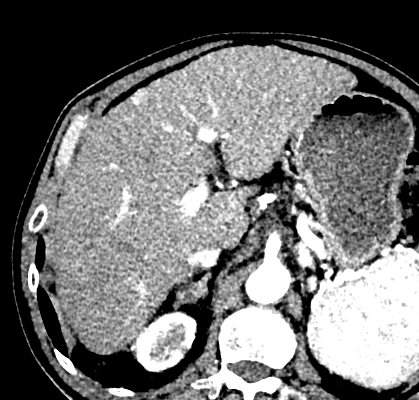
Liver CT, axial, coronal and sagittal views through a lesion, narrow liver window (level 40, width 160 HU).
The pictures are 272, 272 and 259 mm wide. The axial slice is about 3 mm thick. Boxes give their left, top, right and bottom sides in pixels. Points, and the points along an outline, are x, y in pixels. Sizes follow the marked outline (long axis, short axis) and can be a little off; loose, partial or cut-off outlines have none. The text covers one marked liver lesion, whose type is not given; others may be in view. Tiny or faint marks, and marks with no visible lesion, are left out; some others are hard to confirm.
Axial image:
There is a hyperattenuating lesion in the liver, measuring about 13 by 8 mm. It is hyperattenuating to the liver parenchyma by about 40 HU (100 versus 60 HU). Its outline runs through (140, 89) (145, 89) (148, 94) (143, 101) (135, 104) (131, 101) (131, 96).
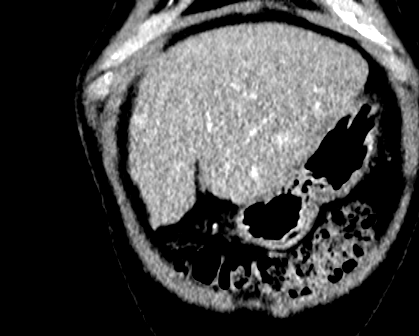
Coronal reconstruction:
12 by 10 mm. Outline: (134, 113) (147, 113) (147, 125) (133, 124) (131, 116).
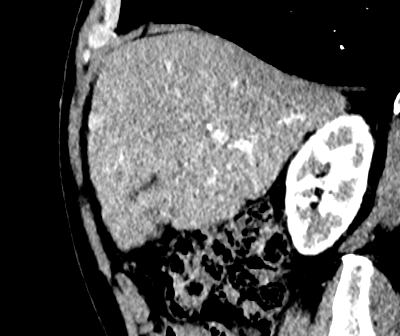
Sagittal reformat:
11 by 10 mm. Its edge follows (91, 113) (102, 113) (103, 121) (101, 125) (90, 125).
IMPRESSION: The lesion is 1.2 x 1.1 x 0.9 cm in extent (transverse x anteroposterior x craniocaudal), about 0.65 mL.